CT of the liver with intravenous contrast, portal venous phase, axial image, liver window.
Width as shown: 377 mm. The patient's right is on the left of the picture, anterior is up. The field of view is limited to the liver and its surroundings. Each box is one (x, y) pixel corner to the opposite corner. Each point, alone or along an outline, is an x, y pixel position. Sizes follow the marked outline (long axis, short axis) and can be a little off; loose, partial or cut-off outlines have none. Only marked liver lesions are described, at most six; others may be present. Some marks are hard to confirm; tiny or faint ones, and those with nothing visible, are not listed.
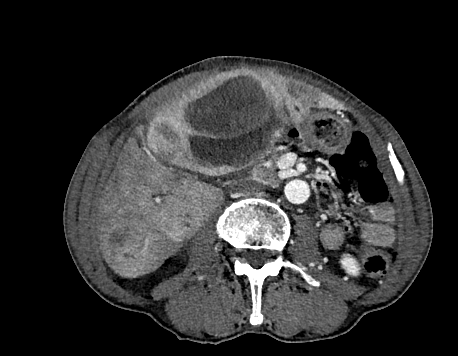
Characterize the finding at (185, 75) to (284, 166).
Hypoattenuating, poorly enhancing lesion mostly in the left hepatic lobe, about 83 x 71 mm. It measures about 35 HU against about 85 HU in the liver around it.
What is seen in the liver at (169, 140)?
Mildly hypoattenuating mass lesion mainly in the right lobe. It measures about 75 HU against about 85 HU in the liver around it.
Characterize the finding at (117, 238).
Hypoattenuating lesion in the right lobe. Its attenuation is about 50 HU; the adjacent liver is about 70 HU.